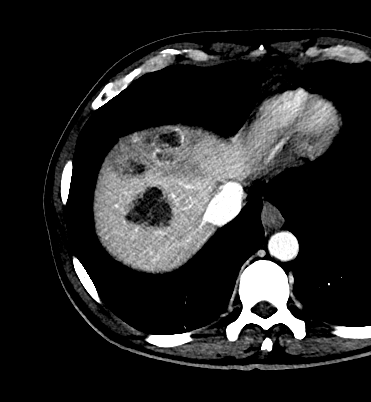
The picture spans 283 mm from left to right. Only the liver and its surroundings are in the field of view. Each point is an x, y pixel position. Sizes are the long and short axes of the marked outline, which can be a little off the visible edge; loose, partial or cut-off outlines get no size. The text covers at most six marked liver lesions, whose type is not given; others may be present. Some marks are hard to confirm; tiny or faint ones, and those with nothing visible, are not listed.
Portal venous CT of the liver, transverse slice, liver window.
- Findings: Two marked liver lesions are seen on this slice. (1) Hypoattenuating lesion mainly in the right lobe, at (133, 159). (2) Round hypoattenuating, poorly enhancing mass, 3.5 x 3.2 cm, in the right hepatic lobe, at (151, 208).
- Appearance: Lesion 1's attenuation is about 85 HU; the adjacent liver is about 110 HU. It shows heterogeneous contrast enhancement, from about 40 to 105 HU.
- Impression: Two liver lesions in the right lobe on this slice.